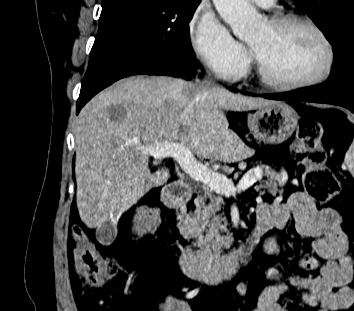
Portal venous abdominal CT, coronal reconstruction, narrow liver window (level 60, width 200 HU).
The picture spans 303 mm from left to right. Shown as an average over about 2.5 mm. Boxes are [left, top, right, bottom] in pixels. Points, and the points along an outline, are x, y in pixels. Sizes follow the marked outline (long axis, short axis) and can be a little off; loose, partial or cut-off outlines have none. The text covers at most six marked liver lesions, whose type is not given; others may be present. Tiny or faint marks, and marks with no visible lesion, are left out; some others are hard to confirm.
On this image: This plane shows at least four marked liver lesions. (1) Oval hypoattenuating, poorly enhancing lesion, 22 x 15 mm, in the right hepatic lobe, outline 107,220 113,223 115,229 113,240 108,244 104,244 103,242 96,240 96,237 100,223. (2) 18 x 16 mm rounded hypoattenuating, poorly enhancing focal lesion in the right liver lobe, outline 111,104 121,104 124,106 126,110 126,114 120,121 111,121 107,116 106,109. (3) Hypoattenuating focal lesion, in the liver, at (191, 90). (4) Hypoattenuating focal lesion, 12 x 11 mm, in the liver, outline 181,124 188,126 189,131 186,136 178,135 178,127. Lesion 1's attenuation is about 35 HU; the adjacent liver is about 70 HU.
Impression: Multiple liver lesions. All are hypoattenuating to the liver.